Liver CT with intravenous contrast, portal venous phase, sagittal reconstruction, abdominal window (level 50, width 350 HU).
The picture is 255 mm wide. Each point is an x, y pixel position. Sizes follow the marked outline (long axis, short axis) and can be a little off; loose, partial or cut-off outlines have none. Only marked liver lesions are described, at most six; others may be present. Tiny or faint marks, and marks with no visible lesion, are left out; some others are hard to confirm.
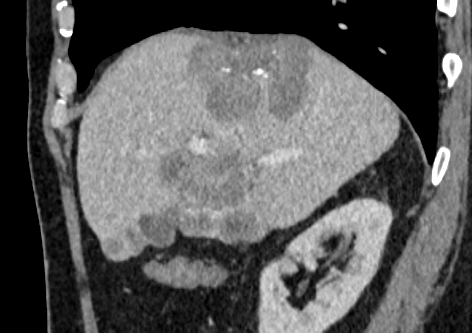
- Findings: Four focal liver lesions are marked on this plane. (1) 68 by 48 mm hypoattenuating mass mainly in the right lobe, subcapsular, at (240, 73). (2) 67 by 52 mm hypoattenuating mass lesion mainly in the right lobe, subcapsular, at (211, 191). (3) 10 by 10 mm rounded poorly enhancing, hypoattenuating lesion in the liver, abutting the liver capsule, at (113, 246). (4) Hypoattenuating focal lesion, 7 mm, in the liver, at (132, 234). Lesion 4 is too small to characterize.
- Appearance: Lesion 1 is hypoattenuating to the liver parenchyma by about 45 HU (60 versus 105 HU). It enhances only in part, measuring from about 30 to 95 HU.
- Impression: Multiple liver lesions, up to 6.8 cm here. All are hypoattenuating to the liver.